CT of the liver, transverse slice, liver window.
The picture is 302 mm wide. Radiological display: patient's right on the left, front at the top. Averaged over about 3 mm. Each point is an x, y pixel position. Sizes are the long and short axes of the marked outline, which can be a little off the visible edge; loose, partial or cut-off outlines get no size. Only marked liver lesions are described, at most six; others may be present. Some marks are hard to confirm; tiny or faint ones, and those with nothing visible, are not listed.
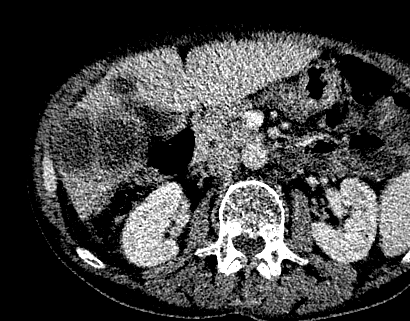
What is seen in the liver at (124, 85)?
Round hypoattenuating lesion in the right lobe, toward the front, about 21 by 18 mm. It is hypoattenuating to the liver parenchyma by about 45 HU (35 versus 80 HU).
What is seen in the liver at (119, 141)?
Large hypoattenuating mass in the right hepatic lobe. It measures about 30 HU against about 75 HU in the liver around it.